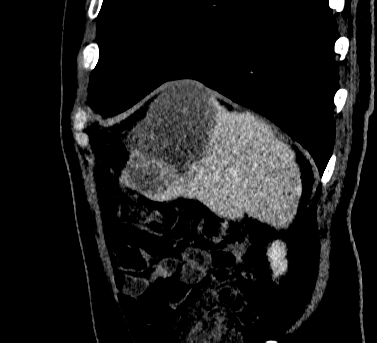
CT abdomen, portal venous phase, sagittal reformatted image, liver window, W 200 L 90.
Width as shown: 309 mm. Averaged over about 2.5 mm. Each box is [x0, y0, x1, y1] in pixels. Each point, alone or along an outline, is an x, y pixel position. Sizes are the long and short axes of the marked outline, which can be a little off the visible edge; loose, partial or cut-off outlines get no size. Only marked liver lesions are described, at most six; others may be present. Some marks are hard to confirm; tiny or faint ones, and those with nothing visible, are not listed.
Findings: This plane shows two marked areas that join into one lesion outside it. (1a) Large poorly enhancing, hypoattenuating part in the right liver lobe, at (178, 135). (1b) Poorly enhancing, hypoattenuating part in the right hepatic lobe, at (173, 86). Part 1a is hypoattenuating to the liver parenchyma by about 50 HU (50 versus 100 HU).